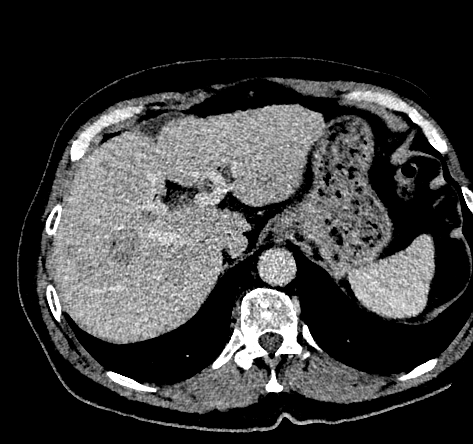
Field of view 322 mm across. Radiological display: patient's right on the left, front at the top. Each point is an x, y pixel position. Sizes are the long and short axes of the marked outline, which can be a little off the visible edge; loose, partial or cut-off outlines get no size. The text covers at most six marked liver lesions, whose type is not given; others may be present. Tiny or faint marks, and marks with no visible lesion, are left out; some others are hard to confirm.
Portal venous CT of the liver, axial slice, narrow liver window (level 60, width 180 HU).
{"findings": "At least two marked liver lesions are seen on this slice. (1) Faintly hypoattenuating lesion, 23 by 21 mm, in the right hepatic lobe, at (122, 247). (2) Hypoattenuating focal lesion in the right liver lobe, toward the front, at (104, 164).", "appearance": "Lesion 1's attenuation is about 65 HU; the adjacent liver is about 80 HU.", "impression": "Multiple liver lesions in the right lobe, up to 2.3 cm here."}